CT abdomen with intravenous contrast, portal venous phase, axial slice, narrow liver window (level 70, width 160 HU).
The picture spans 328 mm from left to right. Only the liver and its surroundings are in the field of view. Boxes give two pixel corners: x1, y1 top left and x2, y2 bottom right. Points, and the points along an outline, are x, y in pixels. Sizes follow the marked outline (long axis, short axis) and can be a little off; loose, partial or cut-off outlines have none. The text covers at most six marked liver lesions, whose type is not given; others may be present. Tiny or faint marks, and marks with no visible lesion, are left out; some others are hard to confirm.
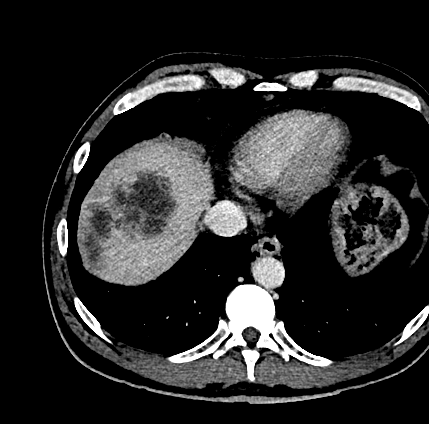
Description: There is a lobulated hypoattenuating, poorly enhancing lesion mostly in the right hepatic lobe, measuring about 92 by 53 mm overall. Its attenuation is about 40 HU; the adjacent liver is about 90 HU. Its outline is notched, as when neighboring lesions touch. Its outline runs through 140,171 150,171 166,178 174,190 175,208 168,218 163,232 154,237 133,237 128,231 118,233 111,227 105,239 99,263 94,266 83,264 80,260 80,243 87,208 92,204 102,204 116,182 132,183.
Impression: Lobulated hypoattenuating, poorly enhancing lesion, 9.2 cm, mostly in the right hepatic lobe.